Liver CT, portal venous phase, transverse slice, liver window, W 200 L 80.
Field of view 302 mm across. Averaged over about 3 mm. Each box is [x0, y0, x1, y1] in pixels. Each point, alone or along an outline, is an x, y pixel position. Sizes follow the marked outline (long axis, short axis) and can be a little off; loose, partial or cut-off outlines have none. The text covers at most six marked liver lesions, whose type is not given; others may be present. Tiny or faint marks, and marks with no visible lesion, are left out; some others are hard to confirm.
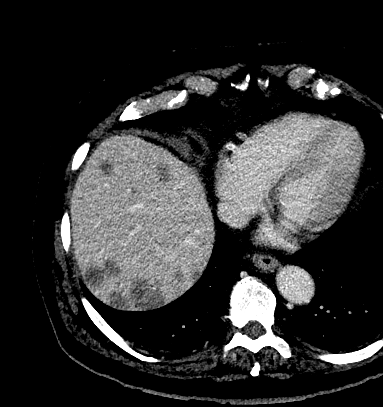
There are six marked areas on this slice; they are parts of three liver lesions. (1a) Poorly enhancing, hypoattenuating part in the right liver lobe, toward the back, abutting the liver capsule, at (144, 294). It is larger on the slices below. (1b) Hypoattenuating, poorly enhancing part in the right lobe, toward the back, subcapsular, at (94, 276). This slice passes near its upper end. (2) Hypoattenuating focal lesion, in the liver, at (164, 173). It is larger on the slices above. (3) Rounded poorly enhancing, hypoattenuating lesion, 1.1 x 1.0 cm, in the right lobe, within [100, 161, 112, 174]. (1c) Hypoattenuating part, in the right hepatic lobe, posteriorly, at (179, 277). It is larger on the slices below. (1d) Hypoattenuating part in the right lobe, posteriorly, subcapsular, at (195, 275). It is larger on the slices below. Part 1a's attenuation is about 60 HU; the adjacent liver is about 95 HU.